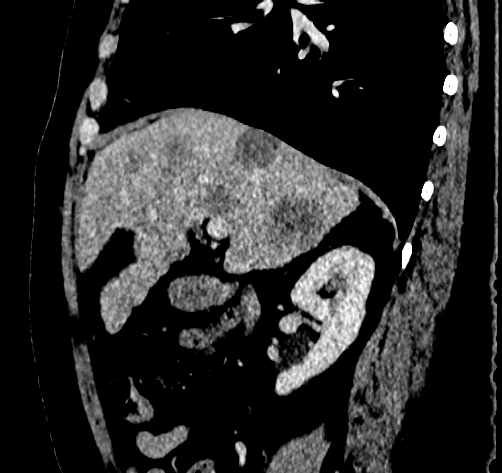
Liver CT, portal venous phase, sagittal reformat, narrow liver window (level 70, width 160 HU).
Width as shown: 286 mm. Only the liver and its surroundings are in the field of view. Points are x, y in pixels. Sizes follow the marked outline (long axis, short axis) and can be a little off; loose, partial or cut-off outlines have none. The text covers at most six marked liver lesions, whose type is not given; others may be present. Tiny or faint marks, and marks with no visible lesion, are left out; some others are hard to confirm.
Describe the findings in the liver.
This plane shows at least five marked areas, which belong to at least four liver lesions. (1) 34 x 33 mm hypoattenuating lesion in the right lobe, subcapsular, at (295, 221). (2a) 28 x 24 mm poorly enhancing, hypoattenuating part in the liver, abutting the liver capsule, at (252, 149). (3) Hypoattenuating focal lesion, 21 x 21 mm, in the liver, at (220, 198). (4) Mildly hypoattenuating mass in the liver, at (131, 165). Only its margin lies in this plane. (2b) Hypoattenuating part in the liver, at (176, 152).
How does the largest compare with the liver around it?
Lesion 1 is hypoattenuating to the liver parenchyma by about 25 HU (55 versus 80 HU).